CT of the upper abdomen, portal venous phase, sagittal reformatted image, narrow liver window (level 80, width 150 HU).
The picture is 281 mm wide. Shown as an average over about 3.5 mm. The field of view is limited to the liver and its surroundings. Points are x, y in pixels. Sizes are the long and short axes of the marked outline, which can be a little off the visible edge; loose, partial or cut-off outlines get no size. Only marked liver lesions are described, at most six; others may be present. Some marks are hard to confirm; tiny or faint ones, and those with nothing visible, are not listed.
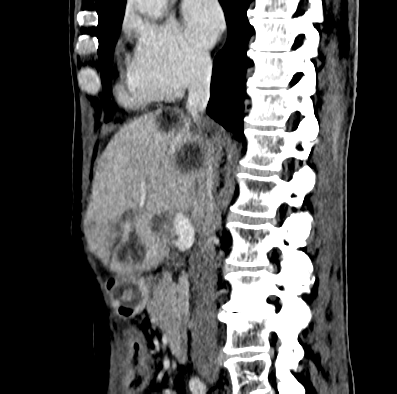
Description: There are four marked areas on this plane; they are parts of three liver lesions. (1) Hypoattenuating, poorly enhancing lesion, in the liver, at (191, 156). (2a) Hypoattenuating, poorly enhancing part in the left hepatic lobe, at (129, 250). This plane passes near its edge. (3) Round poorly enhancing, hypoattenuating lesion, 2.1 x 1.8 cm, in the liver, at (167, 120). (2b) Round hypoattenuating part in the liver, at (161, 223). This plane passes near its edge. Lesion 1 is hypoattenuating to the liver parenchyma by about 40 HU (50 versus 90 HU).
Conclusion: Multiple liver lesions. All are hypoattenuating to the liver.